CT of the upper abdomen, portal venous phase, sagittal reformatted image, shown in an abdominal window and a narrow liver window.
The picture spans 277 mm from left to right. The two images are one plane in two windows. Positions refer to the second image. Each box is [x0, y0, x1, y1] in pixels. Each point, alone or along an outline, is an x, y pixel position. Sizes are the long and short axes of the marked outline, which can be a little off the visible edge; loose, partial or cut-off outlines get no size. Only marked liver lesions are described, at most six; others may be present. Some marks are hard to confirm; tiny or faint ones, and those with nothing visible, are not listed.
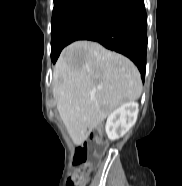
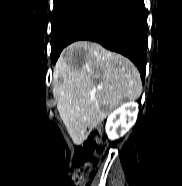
- Findings: There are at least four marked areas on this plane; they are parts of at least three liver lesions. (1a) 40 x 34 mm hypoattenuating part in the right hepatic lobe, within [64, 49, 89, 70]. (2) 20 x 13 mm ovoid hypoattenuating lesion in the right liver lobe, within [100, 105, 113, 113]. (1b) 11 x 10 mm round hypoattenuating part in the right lobe, toward the front, within [58, 76, 63, 82]. (3) Round hypoattenuating lesion, 10 x 9 mm, in the right hepatic lobe, toward the back, within [122, 97, 127, 101].
- Appearance: Part 1a measures about 85 HU against about 110 HU in the liver around it.
- Impression: Multiple liver lesions in the right lobe, up to 4.0 cm here. All are hypoattenuating to the liver.